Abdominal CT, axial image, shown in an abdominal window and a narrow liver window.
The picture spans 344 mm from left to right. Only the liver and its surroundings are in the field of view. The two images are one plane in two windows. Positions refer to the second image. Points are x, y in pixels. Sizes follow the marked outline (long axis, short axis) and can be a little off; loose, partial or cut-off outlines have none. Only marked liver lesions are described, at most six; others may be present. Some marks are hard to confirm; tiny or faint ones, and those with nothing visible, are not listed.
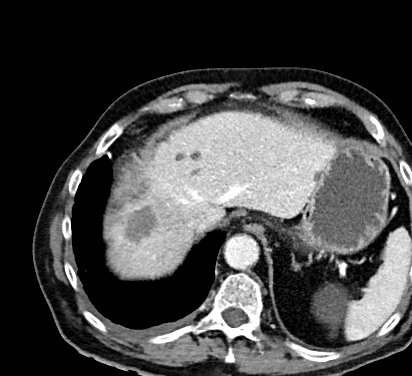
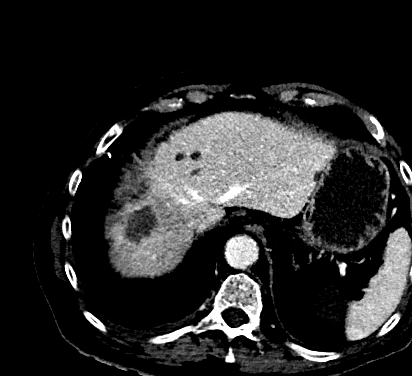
Five marked liver lesions are seen on this slice. (1) 33 by 25 mm ovoid hypoattenuating mass in the liver, at (140, 224). (2) Hypoattenuating lesion, 9 mm, in the liver, at (318, 176). (3) 8 mm hypoattenuating lesion in the liver, at (195, 155). (4) 8 by 6 mm hypoattenuating lesion in the liver, at (180, 156). (5) 5 by 3 mm hypoattenuating lesion in the liver, at (195, 171). At this size, lesions 2, 3, 4 and 5 are too small to characterize. Lesion 1's attenuation is about 60 HU; the adjacent liver is about 130 HU. Its margin is well defined.